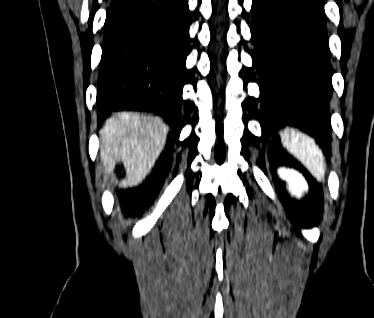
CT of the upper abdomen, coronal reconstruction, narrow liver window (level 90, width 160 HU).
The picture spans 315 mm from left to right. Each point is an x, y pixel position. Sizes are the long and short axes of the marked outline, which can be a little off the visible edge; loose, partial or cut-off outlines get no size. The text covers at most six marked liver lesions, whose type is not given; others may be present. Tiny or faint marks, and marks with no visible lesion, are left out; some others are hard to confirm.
Hypoattenuating lesion in the right lobe, about 16 by 10 mm. It measures about 10 HU against about 120 HU in the liver around it. It is well defined.